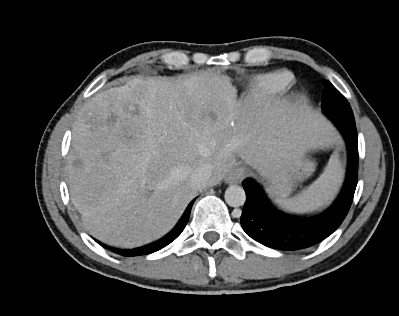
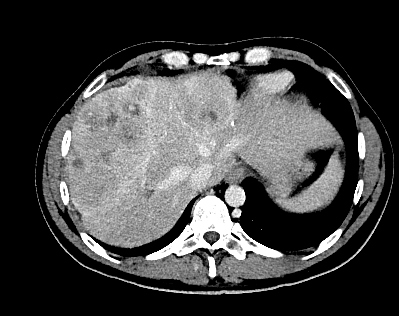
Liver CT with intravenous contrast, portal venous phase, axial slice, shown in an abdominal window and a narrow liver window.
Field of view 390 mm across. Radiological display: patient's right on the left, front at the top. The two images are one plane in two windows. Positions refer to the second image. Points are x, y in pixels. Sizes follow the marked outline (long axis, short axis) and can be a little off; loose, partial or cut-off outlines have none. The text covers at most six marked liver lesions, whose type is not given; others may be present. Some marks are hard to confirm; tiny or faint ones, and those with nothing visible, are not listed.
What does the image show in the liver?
This slice shows two marked liver lesions. (1) Nearly isoattenuating mass lesion, 132 x 78 mm, mostly in the right hepatic lobe, at (112, 134). (2) 55 x 51 mm round almost isoattenuating lesion in the left hepatic lobe, at (205, 104).
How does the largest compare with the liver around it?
Lesion 1's attenuation is about 80 HU; the adjacent liver is about 85 HU.